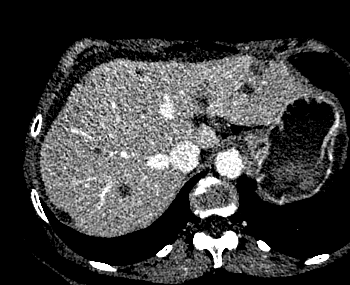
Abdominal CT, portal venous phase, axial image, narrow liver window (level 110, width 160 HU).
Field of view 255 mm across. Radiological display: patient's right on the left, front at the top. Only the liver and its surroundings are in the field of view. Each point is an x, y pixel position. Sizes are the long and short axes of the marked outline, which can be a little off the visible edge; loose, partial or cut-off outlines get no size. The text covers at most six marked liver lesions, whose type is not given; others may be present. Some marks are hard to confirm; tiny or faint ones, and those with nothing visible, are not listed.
Description: Seven focal liver lesions are marked on this slice. (1) Hypoattenuating focal lesion in the liver, at (202, 99). It is larger on the slices above. (2) Round hypoattenuating lesion, in the left liver lobe, at (258, 68). This slice passes near its upper end. (3) 10 by 9 mm round hypoattenuating focal lesion in the right hepatic lobe, toward the back, at (124, 190). (4) 10 by 7 mm oval poorly enhancing, hypoattenuating lesion in the left hepatic lobe, at (246, 88). (5) Hypoattenuating focal lesion, 6 by 4 mm, in the liver, at (139, 72). (6) Hypoattenuating lesion, 4 mm, in the right lobe, at (96, 150). Lesions 5 and 6 are too small to characterize. Lesion 1's attenuation is about 75 HU; the adjacent liver is about 120 HU.
Conclusion: Seven liver lesions in both lobes on this slice. All are hypoattenuating to the liver.